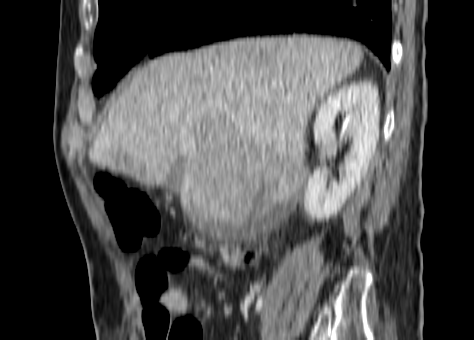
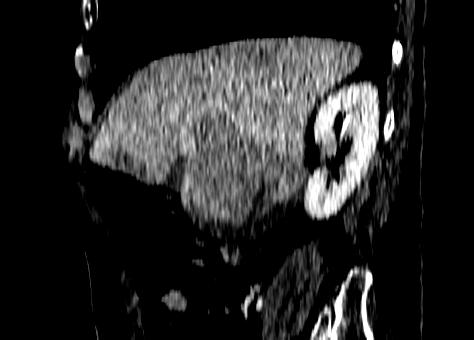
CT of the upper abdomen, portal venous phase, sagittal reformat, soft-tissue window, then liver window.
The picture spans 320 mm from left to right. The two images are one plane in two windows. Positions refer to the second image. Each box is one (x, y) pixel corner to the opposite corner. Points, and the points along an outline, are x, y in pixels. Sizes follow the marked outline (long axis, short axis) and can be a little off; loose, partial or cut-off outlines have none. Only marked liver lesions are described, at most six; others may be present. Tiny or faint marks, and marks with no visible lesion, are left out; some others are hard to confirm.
Findings: At least two marked liver lesions are seen on this plane. (1) Large hypoattenuating mass, mainly in the right lobe, at (238, 180). (2) 1.7 x 1.0 cm ovoid hypoattenuating lesion in the liver, outline 112,148 123,148 123,151 126,152 127,155 130,155 132,165 118,165 117,162 114,162 111,154. Lesion 1 is hypoattenuating to the liver parenchyma by about 30 HU (90 versus 120 HU). It shows heterogeneous contrast enhancement, from about 45 to 115 HU. It may consist of adjoining lesions.
Summary: Multiple liver lesions.